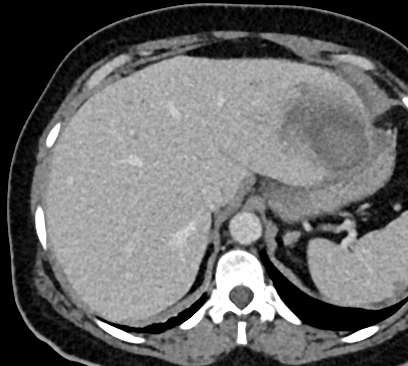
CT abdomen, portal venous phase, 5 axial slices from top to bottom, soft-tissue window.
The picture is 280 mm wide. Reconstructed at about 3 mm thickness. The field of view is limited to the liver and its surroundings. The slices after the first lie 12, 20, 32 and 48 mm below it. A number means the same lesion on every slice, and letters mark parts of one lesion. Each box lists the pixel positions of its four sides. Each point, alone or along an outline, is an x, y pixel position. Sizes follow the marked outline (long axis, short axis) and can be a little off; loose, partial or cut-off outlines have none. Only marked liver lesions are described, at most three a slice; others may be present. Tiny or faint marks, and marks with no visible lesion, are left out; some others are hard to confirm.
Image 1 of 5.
(1) This slice shows a large hypoattenuating, poorly enhancing mass in the left lobe. It measures about 50 HU against about 105 HU in the liver around it. Position: (338, 138).
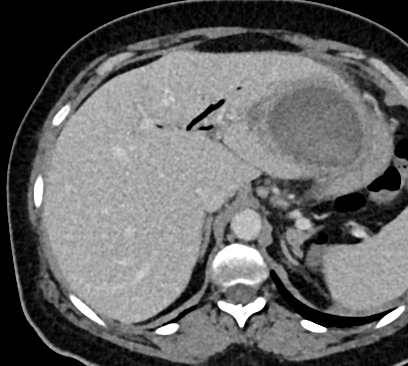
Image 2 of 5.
(1) This slice shows a large hypoattenuating, poorly enhancing lesion mainly in the left lobe. Its attenuation is about 45 HU; the adjacent liver is about 110 HU. Position: (311, 120).
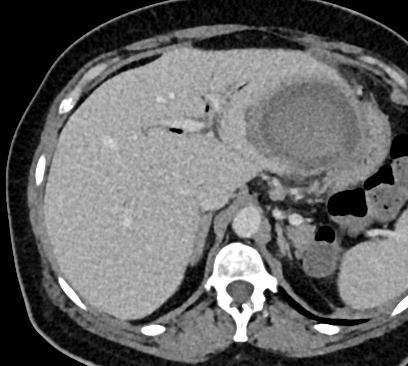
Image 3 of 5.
(1) A hypoattenuating, poorly enhancing mass is seen mainly in the left lobe; it measures about 8.1 x 6.4 cm on this slice. Its attenuation is about 55 HU; the adjacent liver is about 110 HU. Its bounding box is left=245, top=76, right=359, bottom=167.
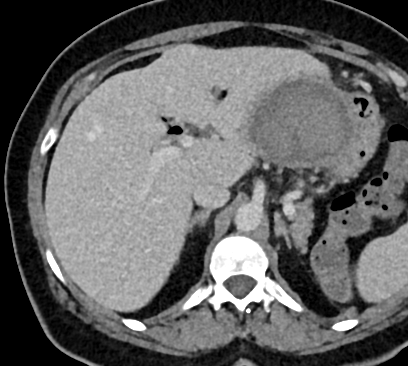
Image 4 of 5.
(1) This slice shows a poorly enhancing, hypoattenuating lesion mainly in the left lobe, about 7.6 x 6.0 cm. It is hypoattenuating to the liver parenchyma by about 55 HU (55 versus 110 HU). Location on the image: left=242, top=74, right=351, bottom=160.
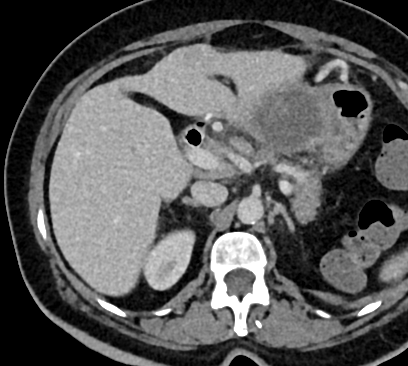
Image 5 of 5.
(1) Hypoattenuating, poorly enhancing lesion in the left hepatic lobe, about 5.5 x 4.4 cm. It measures about 40 HU against about 105 HU in the liver around it. Its bounding box is left=252, top=84, right=329, bottom=146.
Conclusion: These slices show one marked liver lesion in the left lobe.